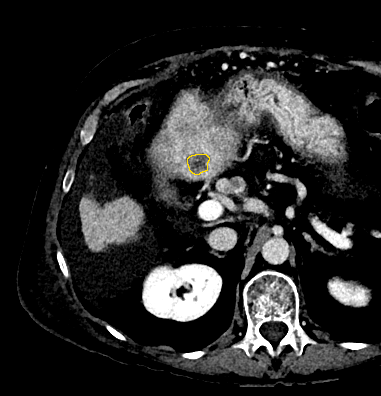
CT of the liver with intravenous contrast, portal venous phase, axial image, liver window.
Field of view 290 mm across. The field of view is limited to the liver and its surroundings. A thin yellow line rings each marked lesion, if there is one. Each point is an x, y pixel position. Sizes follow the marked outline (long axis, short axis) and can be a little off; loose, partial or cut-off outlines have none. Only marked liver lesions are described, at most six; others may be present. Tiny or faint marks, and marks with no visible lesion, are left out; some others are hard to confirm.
FINDINGS: Hypoattenuating focal lesion in the liver, about 1.6 x 1.4 cm. It measures about 70 HU against about 130 HU in the liver around it.
Impression: Hypoattenuating focal lesion, 1.6 cm, in the liver.